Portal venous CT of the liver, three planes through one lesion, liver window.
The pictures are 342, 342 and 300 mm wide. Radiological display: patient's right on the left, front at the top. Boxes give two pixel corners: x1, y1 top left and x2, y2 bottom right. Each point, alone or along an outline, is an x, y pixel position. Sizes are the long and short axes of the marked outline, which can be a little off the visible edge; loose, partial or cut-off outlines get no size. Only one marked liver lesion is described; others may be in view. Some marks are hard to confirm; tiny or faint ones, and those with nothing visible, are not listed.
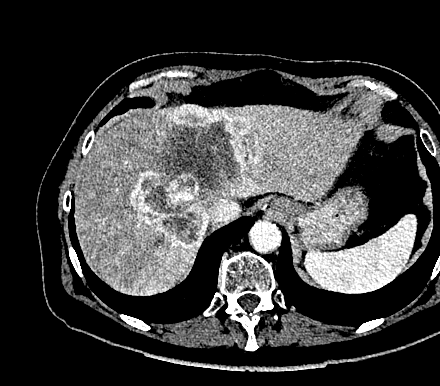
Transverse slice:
A lobulated lesion with heterogeneous contrast enhancement is seen in the liver; it measures about 108 x 73 mm overall on this slice. It is partially enhancing, ranging from about 20 to 125 HU. It could be a cluster of lesions or two adjacent lesions that have merged. Location on the image: x1=132 y1=108 x2=261 y2=243.
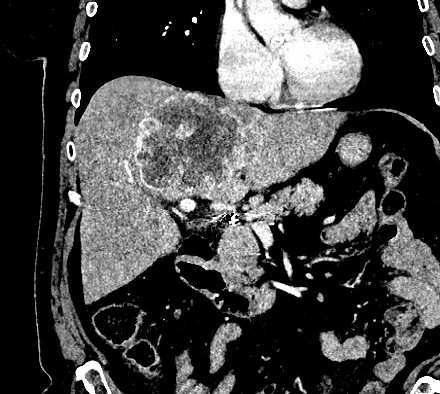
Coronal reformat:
Location on the image: (196, 139).
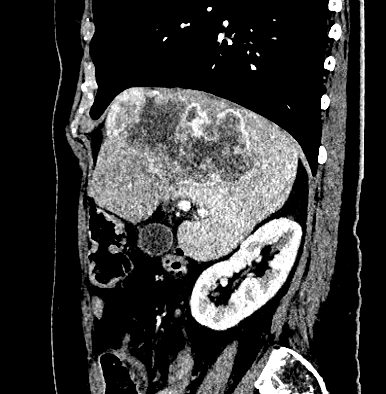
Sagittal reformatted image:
117 x 63 mm overall. Position: x1=110 y1=93 x2=248 y2=185.
Conclusion: Lobulated lesion with heterogeneous contrast enhancement in the liver.